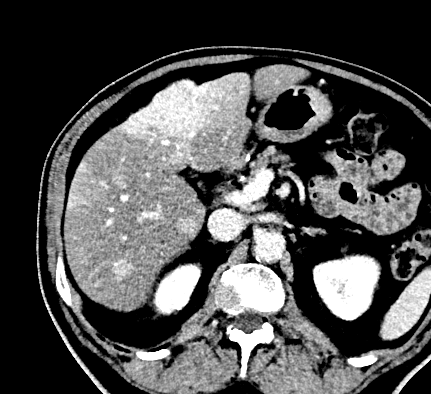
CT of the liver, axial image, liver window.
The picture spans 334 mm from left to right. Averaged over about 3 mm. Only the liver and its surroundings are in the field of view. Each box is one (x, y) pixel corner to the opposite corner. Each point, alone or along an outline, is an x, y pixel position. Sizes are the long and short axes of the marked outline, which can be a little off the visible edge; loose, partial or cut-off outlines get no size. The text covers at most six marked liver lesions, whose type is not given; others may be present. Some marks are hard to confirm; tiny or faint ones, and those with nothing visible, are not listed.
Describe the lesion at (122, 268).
Hyperattenuating focal lesion in the right liver lobe, toward the back. It is hyperattenuating to the liver parenchyma by about 40 HU (95 versus 55 HU).
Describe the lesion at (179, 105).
Large hyperattenuating lesion in the liver, subcapsular. It could be a cluster of lesions or two adjacent lesions that have merged.
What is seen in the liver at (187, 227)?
Hyperattenuating lesion in the right hepatic lobe. Its attenuation is about 90 HU; the adjacent liver is about 55 HU.